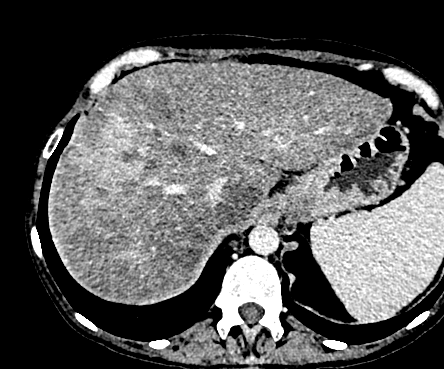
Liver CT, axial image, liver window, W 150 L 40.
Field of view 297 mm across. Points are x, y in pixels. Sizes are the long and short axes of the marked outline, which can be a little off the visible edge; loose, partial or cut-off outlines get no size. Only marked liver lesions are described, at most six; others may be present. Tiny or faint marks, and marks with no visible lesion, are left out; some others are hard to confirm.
At least four marked liver lesions are seen on this slice. (1) Large mildly hypoattenuating mass lesion, in the liver, at (141, 103). (2) Oval hypoattenuating lesion, in the liver, at (239, 198). This slice passes near its upper end. (3) Hypoattenuating lesion in the liver, at (188, 258). (4) Hypoattenuating lesion, in the right hepatic lobe, at (129, 157). Lesion 1's attenuation is about 45 HU; the adjacent liver is about 60 HU. It could be a cluster of lesions or two adjacent lesions that have merged.